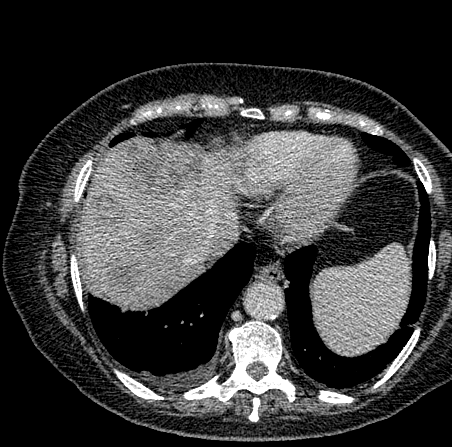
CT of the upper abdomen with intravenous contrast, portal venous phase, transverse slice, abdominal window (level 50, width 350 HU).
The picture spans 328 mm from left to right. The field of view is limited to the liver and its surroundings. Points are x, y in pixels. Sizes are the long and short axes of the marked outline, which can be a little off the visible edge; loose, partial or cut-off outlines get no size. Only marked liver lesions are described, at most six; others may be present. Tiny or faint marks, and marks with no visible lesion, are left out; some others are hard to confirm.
Description: This slice shows four marked liver lesions. (1) 57 by 40 mm poorly enhancing, hypoattenuating mass in the liver, at (159, 169). (2) 27 by 23 mm hypoattenuating lesion in the right liver lobe, at (105, 211). (3) 25 by 22 mm round hypoattenuating lesion in the right hepatic lobe, at (120, 274). (4) Hypoattenuating lesion in the right lobe, at (151, 239). This slice passes near its upper end. Lesion 1 is hypoattenuating to the liver parenchyma by about 30 HU (60 versus 90 HU).
Conclusion: Four liver lesions in both lobes, the largest 5.7 cm on this slice. All are hypoattenuating to the liver.